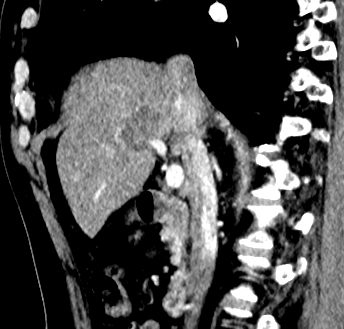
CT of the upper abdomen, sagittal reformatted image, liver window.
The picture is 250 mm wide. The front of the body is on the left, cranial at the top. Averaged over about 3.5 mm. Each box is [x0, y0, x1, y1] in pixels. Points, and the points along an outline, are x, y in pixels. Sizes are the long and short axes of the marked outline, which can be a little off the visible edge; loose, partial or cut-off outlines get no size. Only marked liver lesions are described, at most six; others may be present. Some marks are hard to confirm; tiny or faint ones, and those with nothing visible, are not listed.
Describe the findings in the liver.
A hypoattenuating mass is seen in the liver; it measures about 3.5 x 3.0 cm on this plane.
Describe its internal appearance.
It measures about 50 HU against about 70 HU in the liver around it.
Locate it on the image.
Outline: 142,106 153,107 161,114 163,118 163,126 166,129 167,135 166,137 151,139 149,142 148,150 133,150 129,148 121,137 121,132 124,126 124,122 127,118 133,116.